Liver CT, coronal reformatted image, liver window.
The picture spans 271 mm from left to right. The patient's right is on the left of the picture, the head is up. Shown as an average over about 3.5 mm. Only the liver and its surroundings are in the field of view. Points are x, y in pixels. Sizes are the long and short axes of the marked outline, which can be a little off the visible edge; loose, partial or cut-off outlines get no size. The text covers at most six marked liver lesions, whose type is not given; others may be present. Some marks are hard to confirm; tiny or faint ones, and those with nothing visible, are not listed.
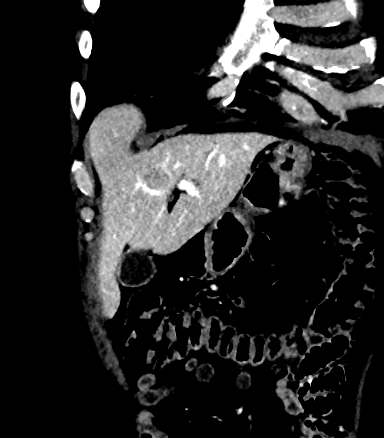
Findings: Hypoattenuating focal lesion in the liver. It is hypoattenuating to the liver parenchyma by about 25 HU (95 versus 120 HU). It lies at (156, 176).
IMPRESSION: Hypoattenuating focal lesion in the liver on this plane.